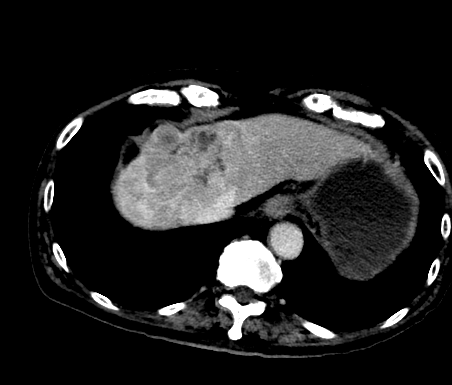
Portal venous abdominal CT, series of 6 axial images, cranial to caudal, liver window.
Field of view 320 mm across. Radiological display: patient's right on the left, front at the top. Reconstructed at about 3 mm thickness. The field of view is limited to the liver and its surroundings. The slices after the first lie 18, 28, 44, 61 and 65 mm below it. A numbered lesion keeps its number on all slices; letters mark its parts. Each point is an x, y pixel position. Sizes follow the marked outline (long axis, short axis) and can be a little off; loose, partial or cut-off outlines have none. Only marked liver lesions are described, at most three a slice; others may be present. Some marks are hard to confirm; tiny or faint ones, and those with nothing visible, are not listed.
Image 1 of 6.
(1) This slice shows a large mass with heterogeneous contrast enhancement in the liver. It ranges from about 70 to 130 HU. Location on the image: (181, 174).
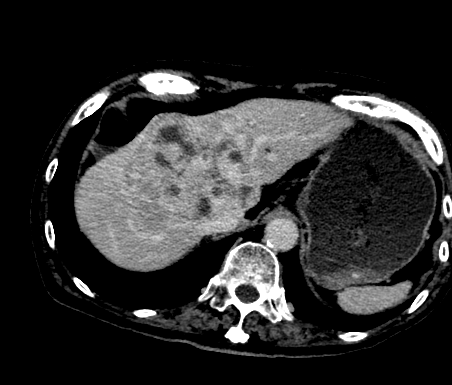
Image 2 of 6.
Two marked liver lesions are seen on this slice. (1) Large mass lesion with heterogeneous enhancement in the liver, at (176, 178). (2) Hypoattenuating focal lesion, in the liver, at (245, 193). Lesion 1's values run from about 45 to 125 HU. Its outline is notched, as when neighboring lesions touch.
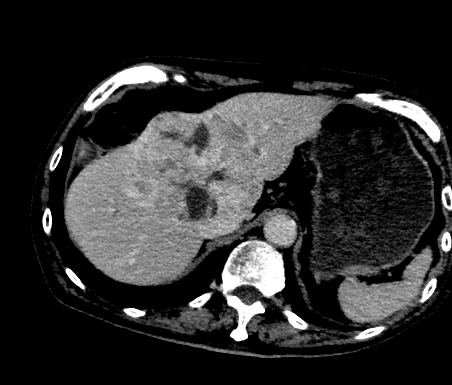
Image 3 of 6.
(1) This slice shows a large lobulated mass with heterogeneous enhancement in the liver. It enhances only in part, measuring from about 25 to 120 HU. Its outline is notched, as when neighboring lesions touch. Position: (191, 158).
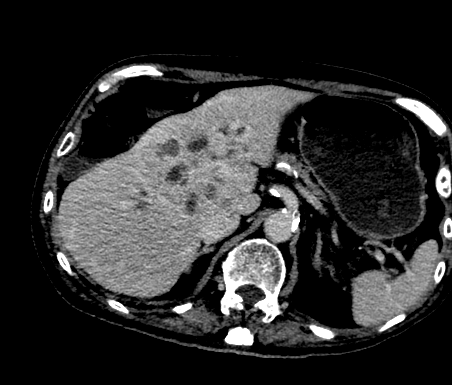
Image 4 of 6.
(1) There is a large lesion with heterogeneous enhancement in the liver. Its values run from about 40 to 120 HU. It may consist of adjoining lesions. Location on the image: (202, 164).
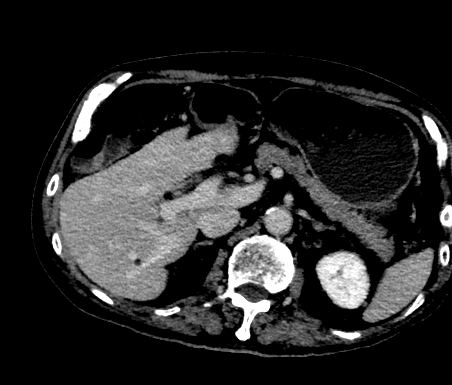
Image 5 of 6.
(3) There is a hypoattenuating lesion in the right hepatic lobe, toward the back, measuring about 0.5 cm. It is too small to characterize. Location on the image: (138, 261).
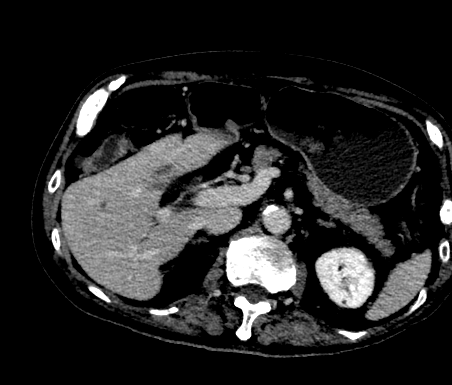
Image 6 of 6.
(4) A hypoattenuating focal lesion is seen in the right liver lobe; it measures about 0.5 cm on this slice. It is too small to characterize. Location on the image: (103, 204).
IMPRESSION: The scan holds four marked liver lesions in both lobes.